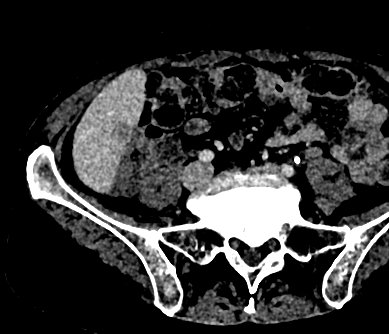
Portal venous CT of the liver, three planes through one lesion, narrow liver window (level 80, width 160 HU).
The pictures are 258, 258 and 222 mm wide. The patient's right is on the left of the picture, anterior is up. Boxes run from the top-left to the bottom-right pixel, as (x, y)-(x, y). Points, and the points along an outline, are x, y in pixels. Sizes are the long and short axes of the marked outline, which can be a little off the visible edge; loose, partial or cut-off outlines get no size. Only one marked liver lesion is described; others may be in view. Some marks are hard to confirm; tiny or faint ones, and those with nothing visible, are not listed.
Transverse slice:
Hypoattenuating focal lesion in the right liver lobe, about 1.3 x 1.2 cm. It is hypoattenuating to the liver parenchyma by about 25 HU (70 versus 95 HU). Its bounding box is (112, 122)-(130, 139).
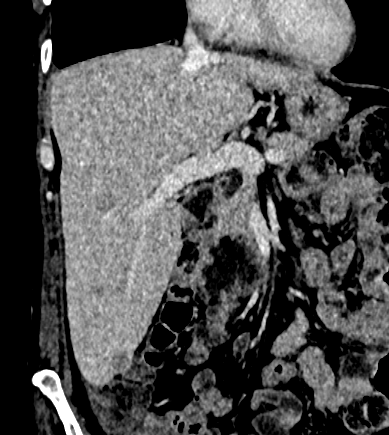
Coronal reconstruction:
1.3 x 1.1 cm. Position: (112, 352)-(130, 368).
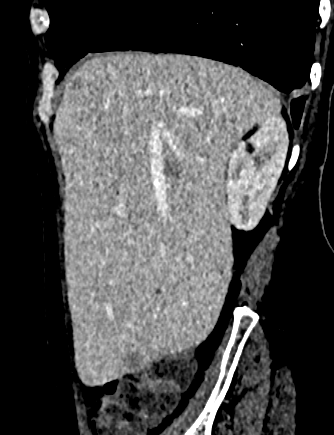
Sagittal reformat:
1.3 x 1.1 cm. Position: (122, 352)-(139, 368).
Conclusion: The lesion spans 13 mm transverse, 12 mm anteroposterior and 11 mm craniocaudal, volume about 0.87 mL.